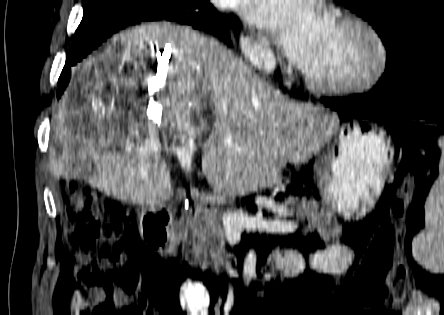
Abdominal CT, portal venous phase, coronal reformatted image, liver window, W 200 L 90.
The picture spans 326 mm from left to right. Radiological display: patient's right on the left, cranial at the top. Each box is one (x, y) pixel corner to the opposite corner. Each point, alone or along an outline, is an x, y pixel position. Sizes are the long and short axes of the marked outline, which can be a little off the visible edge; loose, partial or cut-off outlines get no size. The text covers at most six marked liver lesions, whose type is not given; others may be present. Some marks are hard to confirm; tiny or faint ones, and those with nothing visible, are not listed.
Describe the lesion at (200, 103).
Hypoattenuating lesion in the liver. It is hypoattenuating to the liver parenchyma by about 40 HU (70 versus 110 HU). It enhances only in part, measuring from about 35 to 110 HU.
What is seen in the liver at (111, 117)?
Large hypoattenuating lesion in the right lobe. Its attenuation is about 70 HU; the adjacent liver is about 100 HU. Its attenuation is heterogeneous, from about 40 to 120 HU. Its outline is notched, as when neighboring lesions touch. It contains markedly hyperattenuating material (over 500 HU) at (155, 107).